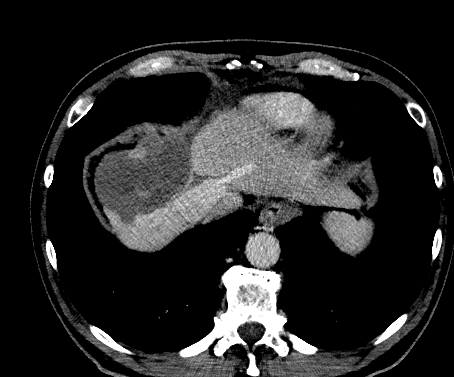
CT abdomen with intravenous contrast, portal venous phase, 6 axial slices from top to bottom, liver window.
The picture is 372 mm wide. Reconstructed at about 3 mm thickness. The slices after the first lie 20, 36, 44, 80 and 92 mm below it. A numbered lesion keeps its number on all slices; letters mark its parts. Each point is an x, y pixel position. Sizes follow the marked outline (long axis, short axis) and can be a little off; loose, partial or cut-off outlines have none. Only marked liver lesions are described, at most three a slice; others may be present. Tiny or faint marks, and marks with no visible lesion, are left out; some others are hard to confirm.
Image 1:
(1) Poorly enhancing, hypoattenuating mass mostly in the right hepatic lobe, about 8.7 x 6.4 cm. Its attenuation is about 55 HU; the adjacent liver is about 110 HU.
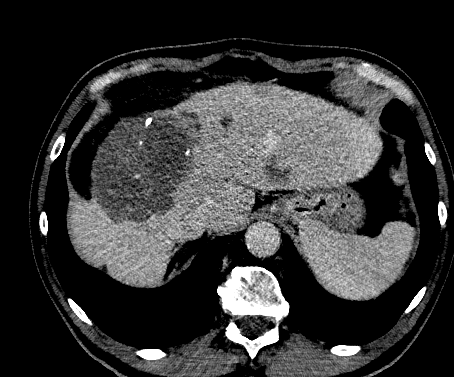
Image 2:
This slice shows four marked liver lesions. (1) 11.1 x 7.3 cm hypoattenuating lesion mainly in the right lobe, abutting the liver capsule, at (136, 177). (2) 2.5 x 2.0 cm poorly enhancing, hypoattenuating lesion in the left hepatic lobe, at (277, 173). (3) Hypoattenuating lesion in the left lobe, at (262, 90). It is larger on the slices below. Lesion 1 is hypoattenuating to the liver parenchyma by about 50 HU (50 versus 100 HU). It contains markedly hyperattenuating material (over 500 HU).
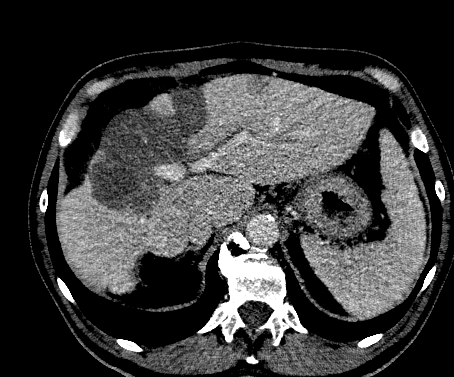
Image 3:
This slice shows two marked liver lesions. (1) Poorly enhancing, hypoattenuating mass lesion mainly in the right lobe, 12.2 x 6.3 cm overall, at (123, 177). (3) 1.8 x 1.5 cm hypoattenuating lesion in the left hepatic lobe, at (258, 85). Lesion 1's attenuation is about 45 HU; the adjacent liver is about 100 HU. Its outline is notched, as when neighboring lesions touch.
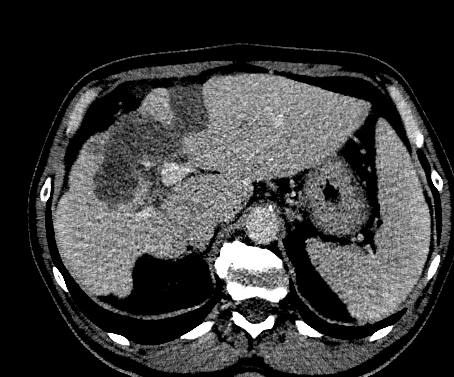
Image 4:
(1) This slice shows a poorly enhancing, hypoattenuating mass lesion mostly in the right hepatic lobe, about 12.2 x 5.6 cm overall. It measures about 50 HU against about 100 HU in the liver around it. Its outline is notched, as when neighboring lesions touch.
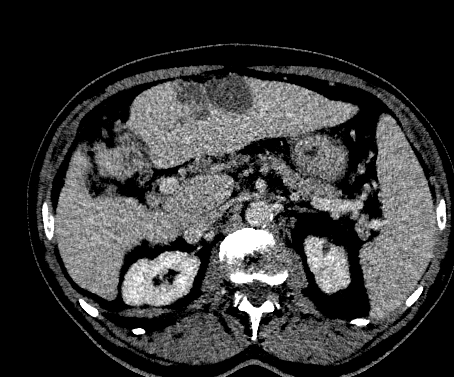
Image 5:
This slice shows two marked areas that join into one lesion outside it. (1a) Lobulated poorly enhancing, hypoattenuating part, 6.4 x 3.5 cm overall, mainly in the left lobe, subcapsular, at (231, 93). (1b) Hypoattenuating part in the right hepatic lobe, at (132, 153). Part 1a measures about 50 HU against about 105 HU in the liver around it. It could be a cluster of lesions or two adjacent lesions that have merged.
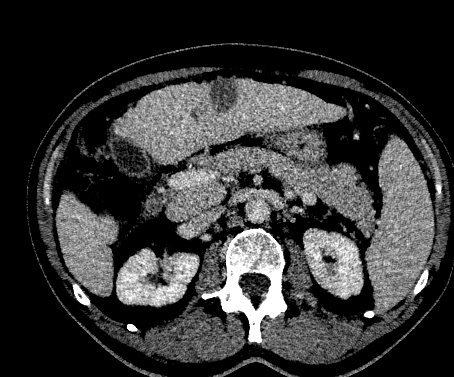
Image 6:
One marked liver lesion appears as two separate parts on this slice. (1a) Poorly enhancing, hypoattenuating part, in the left liver lobe, subcapsular, at (223, 93). It is larger on the slices above. (1b) Hypoattenuating part, in the liver, at (195, 113). This slice passes near its lower end. Part 1a's attenuation is about 50 HU; the adjacent liver is about 105 HU. It is well defined.
Summary: These slices show four marked liver lesions in both lobes.